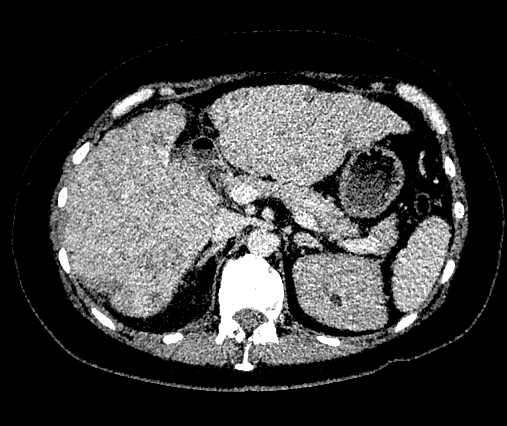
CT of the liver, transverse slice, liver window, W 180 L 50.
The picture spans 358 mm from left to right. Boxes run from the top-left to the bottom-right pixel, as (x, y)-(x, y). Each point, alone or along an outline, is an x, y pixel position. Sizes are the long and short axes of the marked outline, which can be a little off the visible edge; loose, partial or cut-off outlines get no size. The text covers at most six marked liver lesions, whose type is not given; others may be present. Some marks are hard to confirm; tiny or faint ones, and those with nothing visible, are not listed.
{"findings": "This slice shows at least three marked liver lesions. (1) 1.7 x 1.1 cm ovoid hypoattenuating lesion in the right lobe, posteriorly, within (100, 280)-(122, 294). (2) Hypoattenuating lesion in the left hepatic lobe, subcapsular, at (309, 96). (3) Hypoattenuating lesion, 0.7 cm, in the right lobe, posteriorly, within (151, 293)-(159, 301). Lesion 3 is too small to characterize.", "appearance": "Lesion 1's attenuation is about 45 HU; the adjacent liver is about 75 HU.", "impression": "Multiple liver lesions in both lobes. All are hypoattenuating to the liver."}